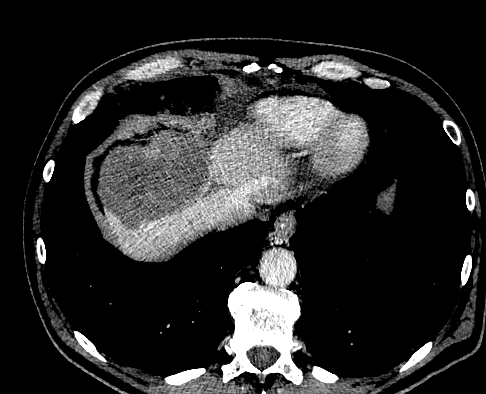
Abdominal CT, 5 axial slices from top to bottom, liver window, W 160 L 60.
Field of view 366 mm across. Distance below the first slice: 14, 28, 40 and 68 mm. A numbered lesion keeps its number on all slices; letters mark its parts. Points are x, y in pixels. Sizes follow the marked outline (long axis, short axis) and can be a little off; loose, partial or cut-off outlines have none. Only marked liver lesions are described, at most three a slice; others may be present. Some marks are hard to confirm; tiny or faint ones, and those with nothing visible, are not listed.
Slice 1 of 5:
(1) Hypoattenuating mass lesion mainly in the right lobe, about 8.8 x 5.8 cm. It measures about 45 HU against about 85 HU in the liver around it.
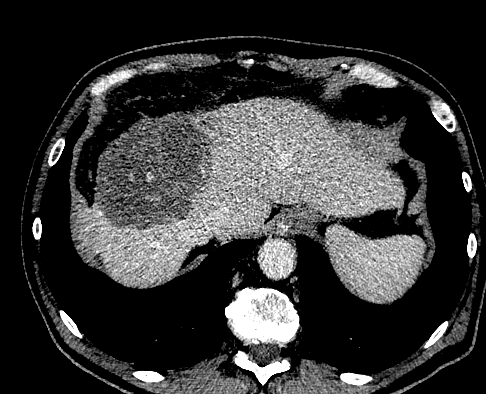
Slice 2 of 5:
Two marked liver lesions are seen on this slice. (1) Hypoattenuating lesion, 9.9 x 7.7 cm, mostly in the right hepatic lobe, abutting the liver capsule, at (148, 177). (2) Hypoattenuating lesion in the right lobe, at (96, 258). Lesion 1 measures about 35 HU against about 80 HU in the liver around it.
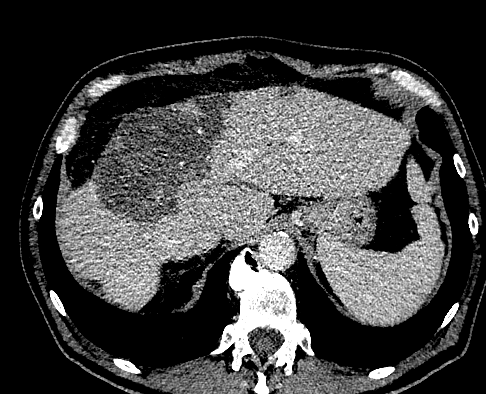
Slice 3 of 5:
Two focal liver lesions are marked on this slice. (1) Hypoattenuating lesion, 12.6 x 7.5 cm, in the liver, subcapsular, at (154, 152). (3) Oval hypoattenuating lesion, 1.3 x 0.9 cm, in the left lobe, subcapsular, at (284, 92). Lesion 1 is hypoattenuating to the liver parenchyma by about 40 HU (35 versus 75 HU).
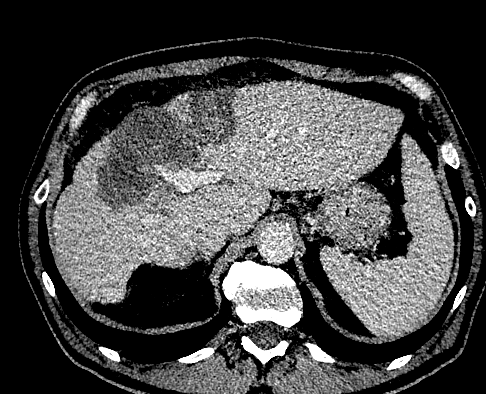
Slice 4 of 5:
(1) A lobulated hypoattenuating mass is seen in the liver; it measures about 12.7 x 5.7 cm overall on this slice. It is hypoattenuating to the liver parenchyma by about 45 HU (35 versus 80 HU). It may consist of adjoining lesions.
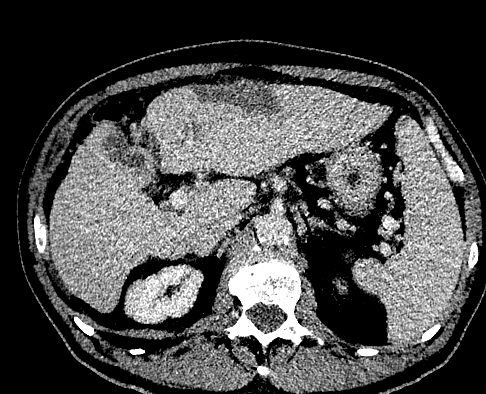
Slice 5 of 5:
This slice shows at least two marked areas that join into one lesion outside it. (1a) Large hypoattenuating part, in the left liver lobe, at (251, 95). It is larger on the slices above. (1b) Hypoattenuating part in the right lobe, at (116, 147). This slice passes near its lower end. Part 1a measures about 40 HU against about 80 HU in the liver around it.
Summary: These slices show three marked liver lesions in both lobes. The largest has a longest axial diameter of 129 mm over all slices, spans 131 mm from top to bottom and holds about 410 mL.